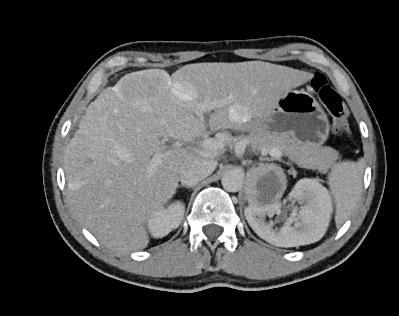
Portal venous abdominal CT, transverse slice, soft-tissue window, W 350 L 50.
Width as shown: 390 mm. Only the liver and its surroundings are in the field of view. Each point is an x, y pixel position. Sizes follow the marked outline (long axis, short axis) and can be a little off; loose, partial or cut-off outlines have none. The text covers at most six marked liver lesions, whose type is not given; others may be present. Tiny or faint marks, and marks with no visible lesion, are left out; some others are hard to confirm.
- Findings: At least three marked liver lesions are seen on this slice. (1) Lesion, in the liver, at (141, 85). (2) Hyperattenuating lesion, 2.0 x 1.6 cm, in the left lobe, at (240, 110). (3) Hyperattenuating focal lesion, in the left lobe, at (187, 95). This slice passes near its lower end.
- Impression: Multiple liver lesions.